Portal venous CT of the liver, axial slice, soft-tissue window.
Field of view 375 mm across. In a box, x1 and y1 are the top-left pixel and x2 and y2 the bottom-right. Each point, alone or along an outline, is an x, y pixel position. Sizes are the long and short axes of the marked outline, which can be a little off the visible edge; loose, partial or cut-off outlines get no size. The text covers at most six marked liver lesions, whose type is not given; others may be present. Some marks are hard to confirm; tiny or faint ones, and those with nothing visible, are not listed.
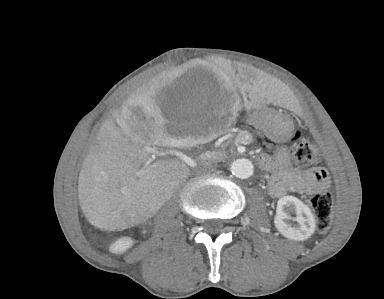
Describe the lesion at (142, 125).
Hypoattenuating mass in the liver. Its attenuation is about 70 HU; the adjacent liver is about 95 HU.
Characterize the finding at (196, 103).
Large hypoattenuating, poorly enhancing mass mostly in the left hepatic lobe. It is hypoattenuating to the liver parenchyma by about 50 HU (45 versus 95 HU).